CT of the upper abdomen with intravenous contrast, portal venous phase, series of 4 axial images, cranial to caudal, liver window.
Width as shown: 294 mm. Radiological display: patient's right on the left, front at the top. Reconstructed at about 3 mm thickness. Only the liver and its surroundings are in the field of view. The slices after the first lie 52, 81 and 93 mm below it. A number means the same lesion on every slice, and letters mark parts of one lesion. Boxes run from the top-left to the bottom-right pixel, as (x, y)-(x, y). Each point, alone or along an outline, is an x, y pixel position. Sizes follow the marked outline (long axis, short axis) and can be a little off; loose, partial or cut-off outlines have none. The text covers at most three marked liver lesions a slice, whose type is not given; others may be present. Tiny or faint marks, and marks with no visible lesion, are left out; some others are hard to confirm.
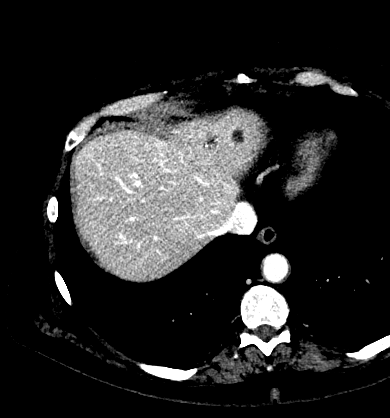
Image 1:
This slice shows two marked liver lesions. (1) 10 by 8 mm round hypoattenuating lesion in the left lobe, within (232, 130)-(242, 142). (2) Hypoattenuating focal lesion in the liver, at (210, 142). Lesion 1 is hypoattenuating to the liver parenchyma by about 80 HU (25 versus 105 HU). Its margin is well defined.
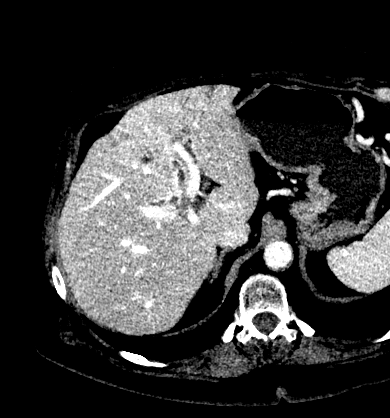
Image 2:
Two focal liver lesions are marked on this slice. (3) Hypoattenuating lesion in the right lobe, anteriorly, at (113, 143). (4) Hypoattenuating lesion, in the right liver lobe, at (145, 159).
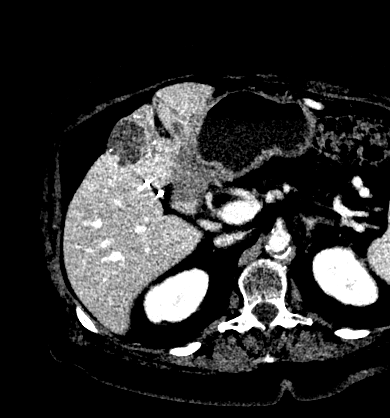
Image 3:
(5) This slice shows a hypoattenuating, poorly enhancing mass lesion in the right hepatic lobe, anteriorly, subcapsular, about 36 by 29 mm. Its attenuation is about 50 HU; the adjacent liver is about 120 HU. It is well defined. Position: (109, 119)-(147, 165).
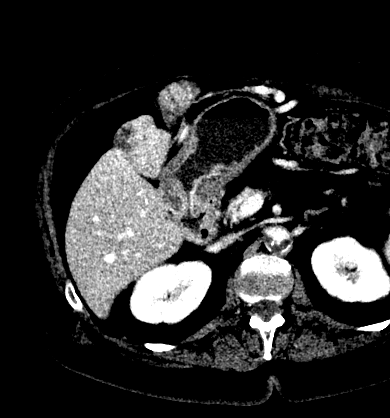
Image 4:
(5) There is a hypoattenuating, poorly enhancing focal lesion in the right liver lobe, toward the front, abutting the liver capsule. This slice passes near its lower end. Its attenuation is about 55 HU; the adjacent liver is about 125 HU. Its margin is well defined. It lies at (124, 140).
IMPRESSION: These slices show five marked liver lesions in both lobes. The largest spans 31 mm transverse, 36 mm anteroposterior and 32 mm craniocaudal, volume about 16 mL.